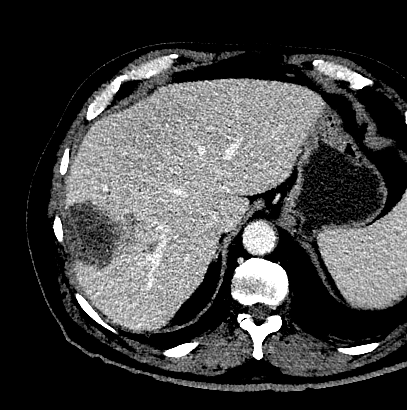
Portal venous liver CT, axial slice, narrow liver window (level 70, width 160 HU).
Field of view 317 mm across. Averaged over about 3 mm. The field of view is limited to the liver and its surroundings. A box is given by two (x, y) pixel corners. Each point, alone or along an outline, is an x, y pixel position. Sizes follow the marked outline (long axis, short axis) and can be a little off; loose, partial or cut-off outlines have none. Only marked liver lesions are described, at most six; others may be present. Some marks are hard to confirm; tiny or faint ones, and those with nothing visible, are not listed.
FINDINGS: A poorly enhancing, hypoattenuating mass is seen in the right lobe. Its attenuation is about 35 HU; the adjacent liver is about 95 HU. It lies at (93, 236).
IMPRESSION: Poorly enhancing, hypoattenuating mass in the right lobe.